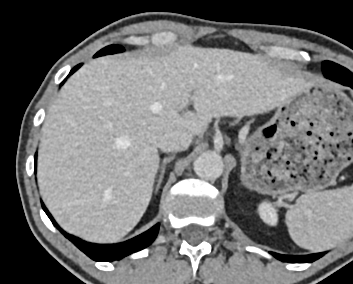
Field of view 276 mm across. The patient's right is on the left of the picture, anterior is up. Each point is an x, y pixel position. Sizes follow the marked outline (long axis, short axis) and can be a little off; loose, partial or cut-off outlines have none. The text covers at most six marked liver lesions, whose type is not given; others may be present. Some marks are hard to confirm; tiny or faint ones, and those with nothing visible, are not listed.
CT of the upper abdomen, portal venous phase, axial slice, soft-tissue window.
- Findings: There is a hypoattenuating lesion in the right hepatic lobe, posteriorly. It is larger on the slices below.
- Position: (65, 219).
- Impression: Hypoattenuating lesion in the right hepatic lobe on this slice.